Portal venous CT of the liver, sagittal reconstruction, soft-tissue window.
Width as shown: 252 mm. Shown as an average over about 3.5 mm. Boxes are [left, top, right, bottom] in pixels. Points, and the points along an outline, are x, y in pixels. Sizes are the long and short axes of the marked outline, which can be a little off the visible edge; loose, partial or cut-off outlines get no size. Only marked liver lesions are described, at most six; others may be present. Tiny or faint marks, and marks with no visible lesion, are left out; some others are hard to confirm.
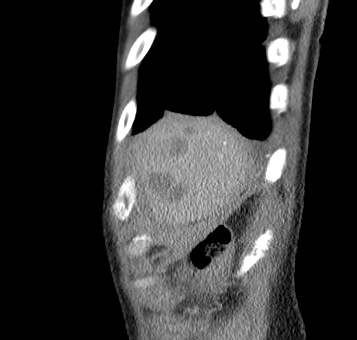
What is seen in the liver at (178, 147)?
Rounded poorly enhancing, hypoattenuating focal lesion in the liver, about 1.4 x 1.3 cm. It is hypoattenuating to the liver parenchyma by about 35 HU (55 versus 90 HU).
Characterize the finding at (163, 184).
Ovoid poorly enhancing, hypoattenuating lesion in the liver, about 2.8 x 1.7 cm. Its attenuation is about 50 HU; the adjacent liver is about 90 HU.
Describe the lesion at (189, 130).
Hypoattenuating lesion in the liver, about 0.6 cm. It is too small to characterize.